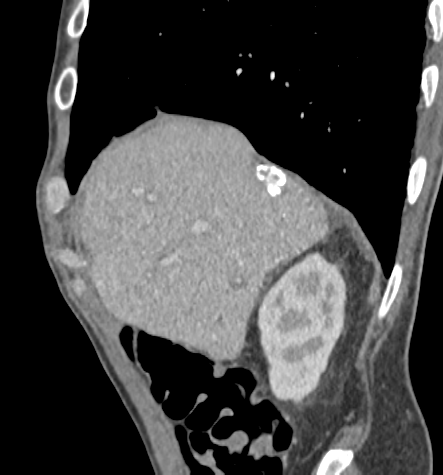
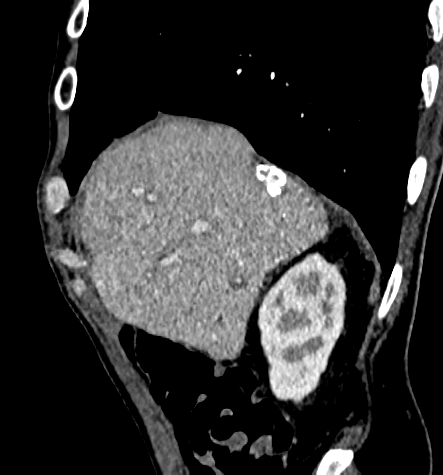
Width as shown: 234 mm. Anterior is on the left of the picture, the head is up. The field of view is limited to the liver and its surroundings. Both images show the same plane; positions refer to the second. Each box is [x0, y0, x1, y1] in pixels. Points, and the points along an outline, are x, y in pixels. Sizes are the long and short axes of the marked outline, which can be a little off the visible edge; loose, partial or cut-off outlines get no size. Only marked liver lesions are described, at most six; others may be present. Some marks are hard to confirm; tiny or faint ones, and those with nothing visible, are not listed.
CT abdomen with intravenous contrast, portal venous phase, sagittal reformat, shown in an abdominal window and a narrow liver window.
There is a hyperattenuating lesion in the right liver lobe, subcapsular, measuring about 20 x 16 mm. It measures about 210 HU against about 95 HU in the liver around it. It contains markedly hyperattenuating material (over 500 HU) at (282, 180). Its outline runs through 263,163 272,163 273,165 280,166 286,174 285,188 279,196 268,196 259,188 255,181 255,172 258,166.